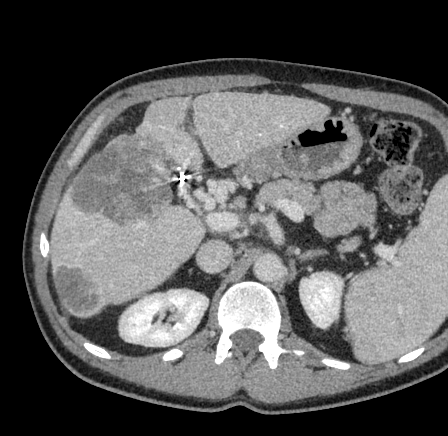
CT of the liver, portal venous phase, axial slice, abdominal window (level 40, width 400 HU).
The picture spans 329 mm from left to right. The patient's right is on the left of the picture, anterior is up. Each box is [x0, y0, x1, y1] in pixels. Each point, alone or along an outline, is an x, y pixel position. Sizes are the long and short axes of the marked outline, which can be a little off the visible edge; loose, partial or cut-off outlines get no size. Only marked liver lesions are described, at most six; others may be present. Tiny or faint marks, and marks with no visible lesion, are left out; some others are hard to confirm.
- Findings: Two marked liver lesions are seen on this slice. (1) Hypoattenuating lesion, 7.8 x 6.1 cm, mainly in the right lobe, abutting the liver capsule, within [71, 135, 169, 224]. (2) 3.9 x 2.6 cm ovoid hypoattenuating, poorly enhancing lesion in the right hepatic lobe, toward the back, subcapsular, within [55, 267, 98, 311].
- Appearance: Lesion 1 is hypoattenuating to the liver parenchyma by about 70 HU (50 versus 120 HU). It enhances only in part, measuring from about 25 to 90 HU.
- Impression: Two liver lesions in the right lobe, the largest 7.8 cm on this slice.